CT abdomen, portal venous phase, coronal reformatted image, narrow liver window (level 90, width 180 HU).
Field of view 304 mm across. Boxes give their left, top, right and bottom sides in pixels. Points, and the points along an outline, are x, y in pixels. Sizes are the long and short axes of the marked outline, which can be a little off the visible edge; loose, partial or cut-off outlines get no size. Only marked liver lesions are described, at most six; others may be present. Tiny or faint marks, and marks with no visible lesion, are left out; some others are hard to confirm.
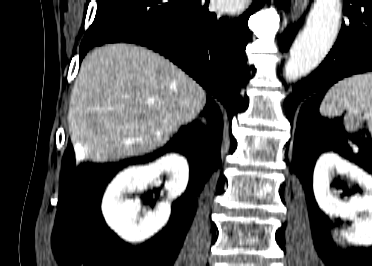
This plane shows a hyperattenuating focal lesion in the right hepatic lobe, subcapsular. Position: (80, 149).